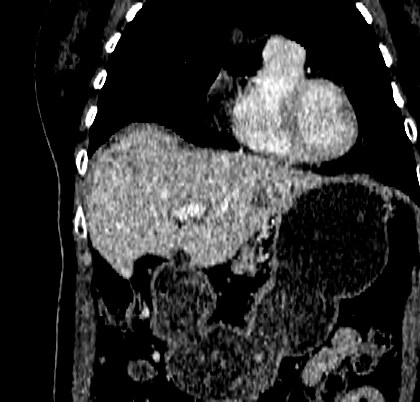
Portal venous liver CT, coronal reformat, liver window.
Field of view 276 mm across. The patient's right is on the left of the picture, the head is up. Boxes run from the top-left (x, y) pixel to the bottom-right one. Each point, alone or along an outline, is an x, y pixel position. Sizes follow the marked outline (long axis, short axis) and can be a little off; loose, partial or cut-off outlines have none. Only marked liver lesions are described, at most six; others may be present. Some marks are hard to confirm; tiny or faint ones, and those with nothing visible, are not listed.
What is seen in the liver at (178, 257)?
Hypoattenuating lesion in the liver, about 12 by 11 mm. It is hypoattenuating to the liver parenchyma by about 90 HU (15 versus 105 HU).
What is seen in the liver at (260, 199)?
Hypoattenuating focal lesion in the left lobe. This plane passes near its edge. It is hypoattenuating to the liver parenchyma by about 40 HU (65 versus 105 HU).